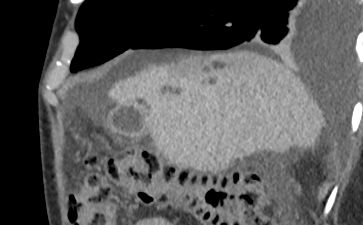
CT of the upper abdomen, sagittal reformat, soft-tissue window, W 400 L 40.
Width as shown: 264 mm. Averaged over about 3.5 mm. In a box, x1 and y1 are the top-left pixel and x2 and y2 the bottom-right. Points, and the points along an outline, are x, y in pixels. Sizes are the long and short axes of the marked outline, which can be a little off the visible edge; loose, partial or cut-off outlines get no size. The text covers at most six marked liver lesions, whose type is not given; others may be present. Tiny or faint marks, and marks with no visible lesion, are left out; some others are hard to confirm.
Description: Hypoattenuating mass in the right liver lobe. It is hypoattenuating to the liver parenchyma by about 25 HU (65 versus 90 HU). Its attenuation is heterogeneous, from about 15 to 90 HU. Position: (191, 69).
Impression: Hypoattenuating mass in the right liver lobe.